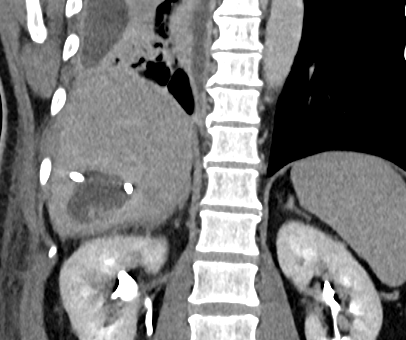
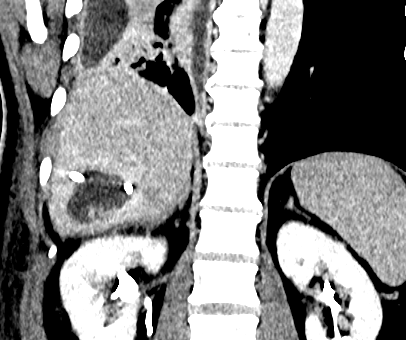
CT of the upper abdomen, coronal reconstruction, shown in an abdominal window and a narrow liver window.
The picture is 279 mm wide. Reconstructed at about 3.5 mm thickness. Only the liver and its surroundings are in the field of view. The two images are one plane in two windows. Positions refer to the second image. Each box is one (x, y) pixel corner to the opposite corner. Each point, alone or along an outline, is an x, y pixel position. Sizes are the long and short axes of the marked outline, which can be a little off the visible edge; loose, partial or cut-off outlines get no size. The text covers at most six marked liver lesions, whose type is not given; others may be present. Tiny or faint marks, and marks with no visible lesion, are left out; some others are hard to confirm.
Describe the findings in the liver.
Oval hypoattenuating lesion in the right hepatic lobe, about 46 by 33 mm.
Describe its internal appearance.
It is hypoattenuating to the liver parenchyma by about 70 HU (20 versus 90 HU). It is heterogeneous, ranging from about 0 to 60 HU. It is well circumscribed. It contains markedly hyperattenuating material (over 1000 HU) at (125, 186).
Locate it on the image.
Position: (67, 170) to (127, 223).